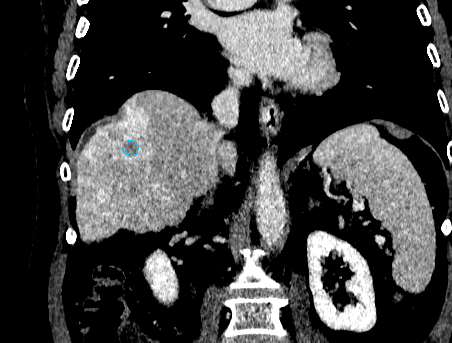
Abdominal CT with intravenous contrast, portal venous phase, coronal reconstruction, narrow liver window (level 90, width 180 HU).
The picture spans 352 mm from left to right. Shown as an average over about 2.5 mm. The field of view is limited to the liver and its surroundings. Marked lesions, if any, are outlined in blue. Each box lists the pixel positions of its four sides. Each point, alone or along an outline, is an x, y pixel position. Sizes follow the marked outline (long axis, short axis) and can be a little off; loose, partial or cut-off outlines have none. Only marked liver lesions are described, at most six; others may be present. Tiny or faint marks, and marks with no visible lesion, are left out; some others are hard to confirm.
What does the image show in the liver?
A hypoattenuating lesion is seen in the right hepatic lobe; it measures about 12 x 11 mm on this plane.
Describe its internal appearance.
It is hypoattenuating to the liver parenchyma by about 40 HU (85 versus 125 HU).